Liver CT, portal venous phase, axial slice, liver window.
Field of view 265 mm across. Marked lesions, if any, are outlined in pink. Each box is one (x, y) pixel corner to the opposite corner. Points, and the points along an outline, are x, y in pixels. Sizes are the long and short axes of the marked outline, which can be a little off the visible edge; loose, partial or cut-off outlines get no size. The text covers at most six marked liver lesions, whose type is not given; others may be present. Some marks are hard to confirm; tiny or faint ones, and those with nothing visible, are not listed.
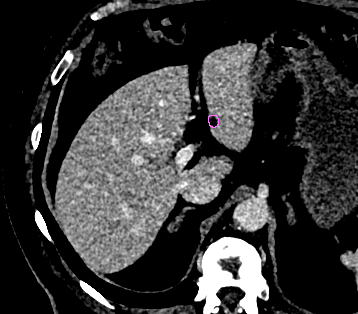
{"findings": "Hypoattenuating lesion in the left liver lobe, subcapsular, about 8 mm. It is too small to characterize.", "impression": "Hypoattenuating lesion in the left liver lobe, 8 mm on this slice."}